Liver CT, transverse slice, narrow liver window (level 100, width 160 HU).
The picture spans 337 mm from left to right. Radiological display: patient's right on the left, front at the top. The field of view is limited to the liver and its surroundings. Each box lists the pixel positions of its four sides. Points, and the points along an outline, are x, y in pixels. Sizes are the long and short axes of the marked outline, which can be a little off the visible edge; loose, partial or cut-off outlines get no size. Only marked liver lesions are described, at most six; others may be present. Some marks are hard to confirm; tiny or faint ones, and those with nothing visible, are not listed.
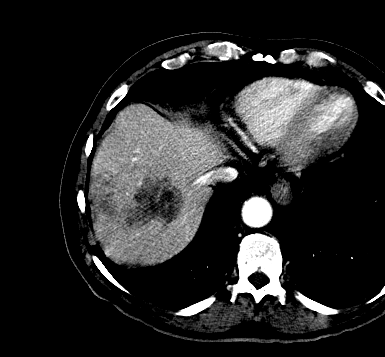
On this image: Two marked liver lesions are seen on this slice. (1) Hypoattenuating mass lesion, 5.5 x 4.4 cm, in the right hepatic lobe, outline (163, 177) (167, 177) (172, 184) (181, 192) (183, 197) (182, 205) (176, 217) (169, 222) (166, 222) (160, 219) (152, 219) (144, 225) (127, 224) (126, 212) (128, 209) (134, 205) (135, 203) (134, 195) (137, 189) (142, 185) (143, 181) (146, 178) (159, 179). (2) Mildly hypoattenuating lesion in the right lobe, at (103, 201). This slice passes near its upper end. Lesion 1 is hypoattenuating to the liver parenchyma by about 45 HU (60 versus 105 HU).
IMPRESSION: Multiple liver lesions in the right lobe, up to 5.5 cm here.